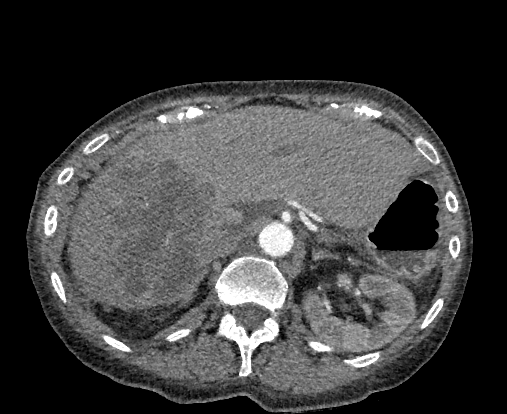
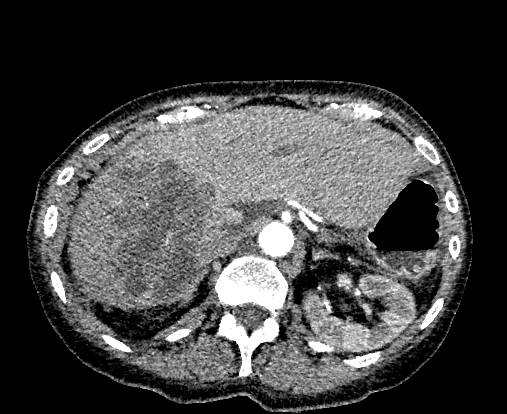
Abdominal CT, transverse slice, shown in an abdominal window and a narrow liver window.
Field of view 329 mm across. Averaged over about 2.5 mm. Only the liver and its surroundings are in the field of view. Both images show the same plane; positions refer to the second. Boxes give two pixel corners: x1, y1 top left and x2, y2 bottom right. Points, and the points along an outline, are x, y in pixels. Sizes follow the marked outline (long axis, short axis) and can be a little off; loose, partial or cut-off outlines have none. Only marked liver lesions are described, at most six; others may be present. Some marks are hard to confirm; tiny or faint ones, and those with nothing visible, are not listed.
There is a lobulated lesion mainly in the right lobe, measuring about 98 x 74 mm overall. It could be a cluster of lesions or two adjacent lesions that have merged. Its outline runs through 130,158 172,161 197,183 209,184 214,195 199,240 204,269 198,279 182,293 167,299 139,298 125,304 113,292 122,289 115,274 111,241 116,225 108,208 95,194 107,193 109,167.